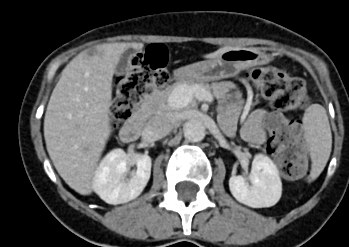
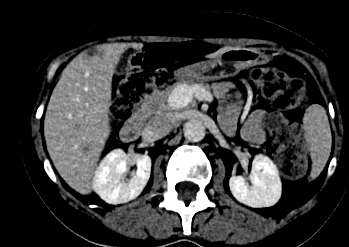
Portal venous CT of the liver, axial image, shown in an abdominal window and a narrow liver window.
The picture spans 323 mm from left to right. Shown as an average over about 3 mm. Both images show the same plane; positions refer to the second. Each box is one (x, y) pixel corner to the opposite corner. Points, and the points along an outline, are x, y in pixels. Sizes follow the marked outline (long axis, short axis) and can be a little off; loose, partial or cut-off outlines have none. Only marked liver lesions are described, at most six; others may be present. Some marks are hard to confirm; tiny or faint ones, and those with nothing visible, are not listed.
On this image: This slice shows two marked liver lesions. (1) Ovoid hypoattenuating, poorly enhancing lesion, 17 x 10 mm, in the right liver lobe, toward the front, outline 90,46 95,46 101,49 103,51 103,54 101,56 98,55 88,56 86,54 86,51. (2) 10 x 8 mm round hypoattenuating lesion in the right lobe, outline 86,144 88,144 90,146 90,149 87,152 83,152 81,150 81,147. Lesion 1 measures about 55 HU against about 110 HU in the liver around it.
Summary: Two liver lesions in the right lobe, the largest 1.7 cm on this slice.